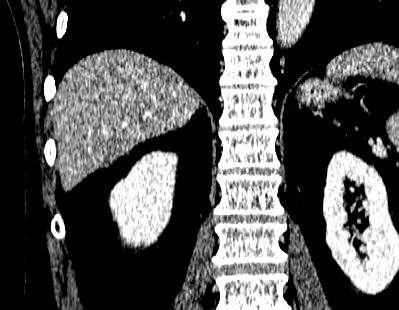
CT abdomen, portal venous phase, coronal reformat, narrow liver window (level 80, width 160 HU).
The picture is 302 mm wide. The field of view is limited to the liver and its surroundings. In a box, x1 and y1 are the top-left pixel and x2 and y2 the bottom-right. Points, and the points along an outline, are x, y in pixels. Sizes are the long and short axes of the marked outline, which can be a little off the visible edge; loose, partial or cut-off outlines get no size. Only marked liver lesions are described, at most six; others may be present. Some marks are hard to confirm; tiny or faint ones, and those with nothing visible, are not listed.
FINDINGS: A mildly hypoattenuating focal lesion is seen in the right liver lobe, subcapsular. It is hypoattenuating to the liver parenchyma by about 10 HU (80 versus 90 HU). Position: (106, 150).
Conclusion: Mildly hypoattenuating focal lesion in the right liver lobe on this plane.